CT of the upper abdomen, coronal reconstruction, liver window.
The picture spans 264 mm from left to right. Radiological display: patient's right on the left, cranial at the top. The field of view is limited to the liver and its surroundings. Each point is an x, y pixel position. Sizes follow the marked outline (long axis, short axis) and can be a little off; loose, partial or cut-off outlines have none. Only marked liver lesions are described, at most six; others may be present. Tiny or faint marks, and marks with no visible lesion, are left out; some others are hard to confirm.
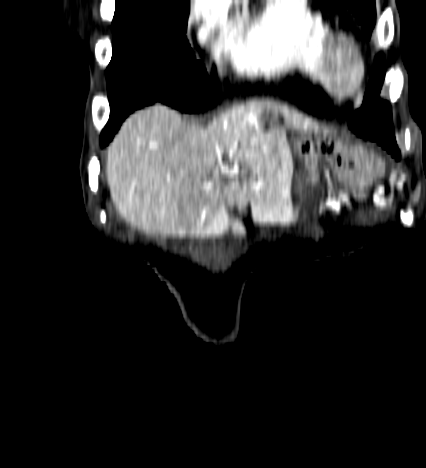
A hypoattenuating lesion is seen in the left liver lobe; it measures about 16 by 14 mm on this plane. It measures about 85 HU against about 125 HU in the liver around it.